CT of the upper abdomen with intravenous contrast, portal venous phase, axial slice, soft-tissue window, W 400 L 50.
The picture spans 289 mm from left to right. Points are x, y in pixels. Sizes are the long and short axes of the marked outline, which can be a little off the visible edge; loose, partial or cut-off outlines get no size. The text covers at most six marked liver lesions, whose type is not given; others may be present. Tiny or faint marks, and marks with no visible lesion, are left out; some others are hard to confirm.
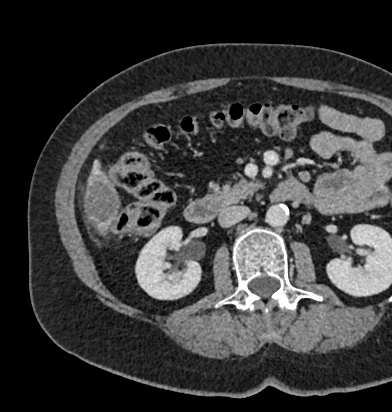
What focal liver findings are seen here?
There is a rounded lesion in the right lobe, measuring about 30 by 26 mm.